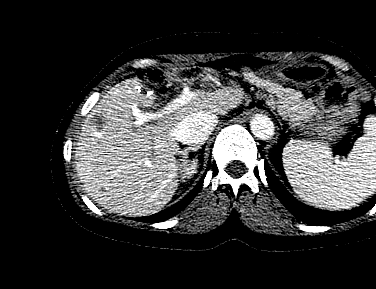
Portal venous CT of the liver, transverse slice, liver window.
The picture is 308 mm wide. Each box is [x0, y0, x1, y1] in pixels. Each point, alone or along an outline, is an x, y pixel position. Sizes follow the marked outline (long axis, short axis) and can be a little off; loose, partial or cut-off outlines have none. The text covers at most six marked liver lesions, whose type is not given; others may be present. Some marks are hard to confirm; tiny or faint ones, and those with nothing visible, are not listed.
- Findings: This slice shows a hypoattenuating focal lesion in the right lobe, about 1.4 x 1.2 cm.
- Appearance: It is hypoattenuating to the liver parenchyma by about 40 HU (75 versus 115 HU).
- Position: [91, 114, 105, 130].
- Impression: Hypoattenuating focal lesion, 1.4 cm, in the right lobe.